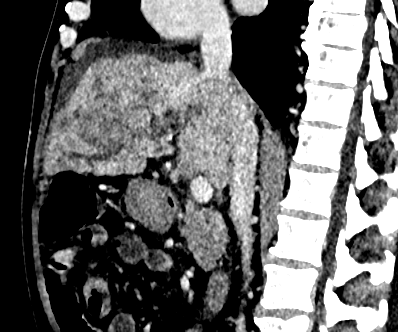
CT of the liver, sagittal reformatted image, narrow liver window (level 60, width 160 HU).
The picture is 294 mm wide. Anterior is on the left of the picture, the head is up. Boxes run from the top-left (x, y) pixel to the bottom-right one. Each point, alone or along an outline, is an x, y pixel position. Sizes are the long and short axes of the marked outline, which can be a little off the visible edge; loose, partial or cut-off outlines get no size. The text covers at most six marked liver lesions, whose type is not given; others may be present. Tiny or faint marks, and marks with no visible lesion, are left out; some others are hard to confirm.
{"findings": "There is a large mildly hypoattenuating mass lesion in the left liver lobe.", "appearance": "It is hypoattenuating to the liver parenchyma by about 15 HU (60 versus 75 HU). It is heterogeneous, ranging from about 30 to 90 HU. It could be a cluster of lesions or two adjacent lesions that have merged.", "position": "(113, 130).", "impression": "Large mildly hypoattenuating mass lesion in the left liver lobe on this plane."}